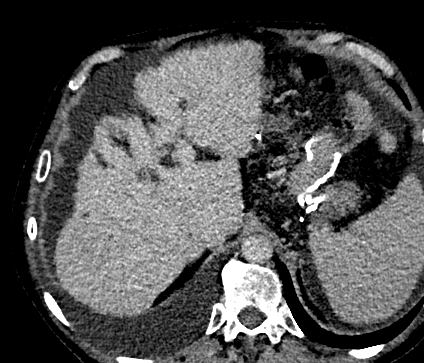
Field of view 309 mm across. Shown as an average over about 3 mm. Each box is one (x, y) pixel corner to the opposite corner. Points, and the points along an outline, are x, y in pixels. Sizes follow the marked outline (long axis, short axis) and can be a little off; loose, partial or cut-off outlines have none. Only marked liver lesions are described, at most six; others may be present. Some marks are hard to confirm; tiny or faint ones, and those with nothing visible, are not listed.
Abdominal CT, axial image, liver window.
{"findings": "This slice shows a hypoattenuating lesion in the liver, about 8 x 6 mm. At this size it is too small to characterize.", "position": "(178, 99) to (186, 109).", "impression": "Hypoattenuating lesion, 8 mm, in the liver."}